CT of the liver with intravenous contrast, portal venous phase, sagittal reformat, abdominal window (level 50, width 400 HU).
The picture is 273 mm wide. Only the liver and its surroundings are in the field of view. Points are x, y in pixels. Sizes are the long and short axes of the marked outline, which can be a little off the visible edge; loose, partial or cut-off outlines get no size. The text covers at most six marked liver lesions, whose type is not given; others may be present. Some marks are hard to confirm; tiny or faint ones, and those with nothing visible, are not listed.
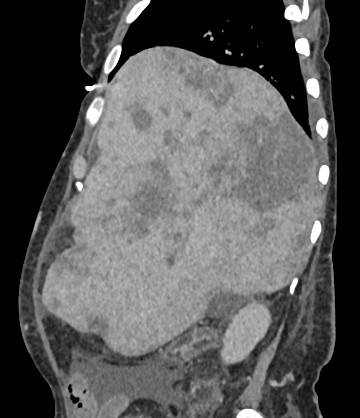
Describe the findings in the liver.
There are at least 15 marked areas on this plane; they are parts of at least seven liver lesions. (1a) Lobulated hypoattenuating part, 101 x 74 mm overall, in the right liver lobe, at (261, 163). (1b) Hypoattenuating part, 67 x 42 mm overall, in the right liver lobe, at (153, 201). (1c) 61 x 28 mm hypoattenuating part in the right hepatic lobe, abutting the liver capsule, at (213, 80). (1d) Hypoattenuating part in the liver, at (69, 262). (1e) Hypoattenuating part, in the right liver lobe, at (176, 240). (2) 24 x 15 mm ovoid poorly enhancing, hypoattenuating lesion in the right hepatic lobe, at (142, 120).
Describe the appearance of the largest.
Part 1a's attenuation is about 50 HU; the adjacent liver is about 90 HU. It enhances only in part, measuring from about 30 to 85 HU. It could be a cluster of lesions or two adjacent lesions that have merged.